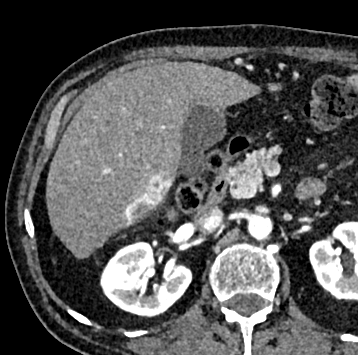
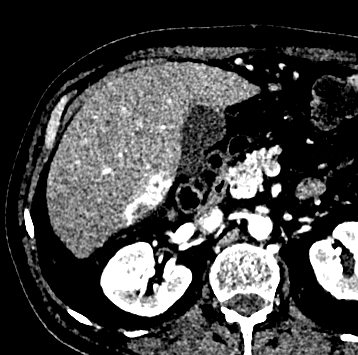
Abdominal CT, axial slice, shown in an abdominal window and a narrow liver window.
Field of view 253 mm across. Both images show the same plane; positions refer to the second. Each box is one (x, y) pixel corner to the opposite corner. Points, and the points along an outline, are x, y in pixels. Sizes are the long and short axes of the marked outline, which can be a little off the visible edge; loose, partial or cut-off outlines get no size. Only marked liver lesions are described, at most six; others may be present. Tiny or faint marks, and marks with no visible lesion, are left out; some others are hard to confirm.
FINDINGS: One marked liver lesion appears as two separate parts on this slice. (1a) Almost isoattenuating part, in the right liver lobe, at (144, 205). It is larger on the slices above. (1b) Hyperattenuating part in the liver, at (158, 183). This slice passes near its lower end. Part 1a's attenuation is about 75 HU; the adjacent liver is about 80 HU.